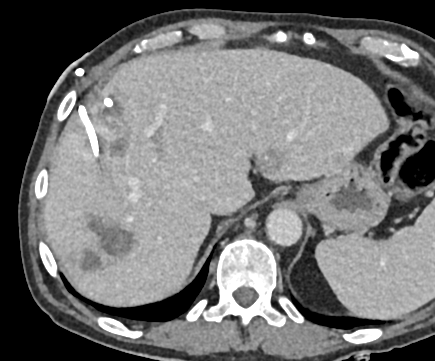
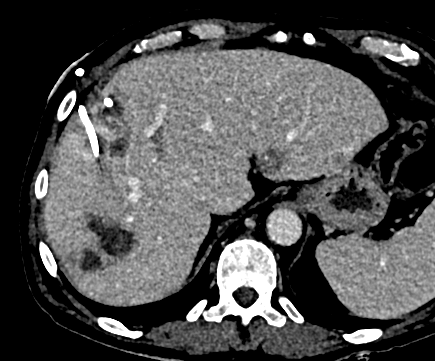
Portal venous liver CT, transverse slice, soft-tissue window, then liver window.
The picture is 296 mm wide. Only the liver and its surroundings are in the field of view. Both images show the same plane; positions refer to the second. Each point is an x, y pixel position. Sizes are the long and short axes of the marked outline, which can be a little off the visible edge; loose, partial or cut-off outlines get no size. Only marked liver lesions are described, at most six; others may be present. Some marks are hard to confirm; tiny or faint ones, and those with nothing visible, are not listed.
This slice shows at least five marked liver lesions. (1) Lobulated hypoattenuating mass lesion in the right liver lobe, toward the back, at (113, 241). It is larger on the slices above. (2) 20 x 16 mm hypoattenuating focal lesion in the liver, at (271, 160). (3) Hypoattenuating focal lesion in the right hepatic lobe, toward the front, at (112, 116). (4) Round hypoattenuating, poorly enhancing focal lesion, in the right hepatic lobe, at (117, 148). It is larger on the slices below. (5) Hypoattenuating focal lesion in the left lobe, at (338, 157). This slice passes near its lower end. Lesion 1 measures about 35 HU against about 110 HU in the liver around it. It is partially enhancing, ranging from about 15 to 80 HU. Its outline is notched, as when neighboring lesions touch.